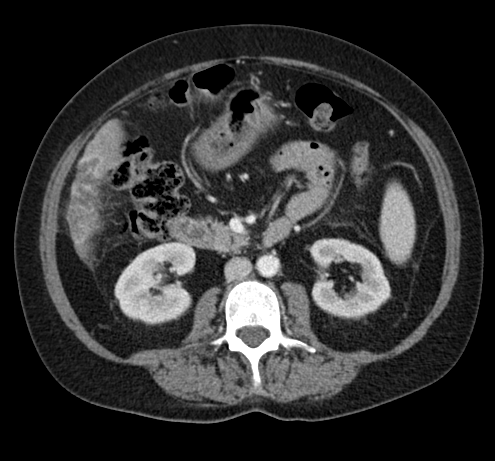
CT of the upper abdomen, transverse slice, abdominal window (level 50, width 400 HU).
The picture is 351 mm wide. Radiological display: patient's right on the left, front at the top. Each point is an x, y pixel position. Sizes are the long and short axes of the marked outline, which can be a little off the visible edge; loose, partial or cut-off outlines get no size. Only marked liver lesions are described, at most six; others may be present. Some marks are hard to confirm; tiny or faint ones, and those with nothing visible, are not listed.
Mass in the right hepatic lobe, subcapsular. It is larger on the slices above. It is heterogeneous, ranging from about 20 to 90 HU. Location on the image: (85, 192).